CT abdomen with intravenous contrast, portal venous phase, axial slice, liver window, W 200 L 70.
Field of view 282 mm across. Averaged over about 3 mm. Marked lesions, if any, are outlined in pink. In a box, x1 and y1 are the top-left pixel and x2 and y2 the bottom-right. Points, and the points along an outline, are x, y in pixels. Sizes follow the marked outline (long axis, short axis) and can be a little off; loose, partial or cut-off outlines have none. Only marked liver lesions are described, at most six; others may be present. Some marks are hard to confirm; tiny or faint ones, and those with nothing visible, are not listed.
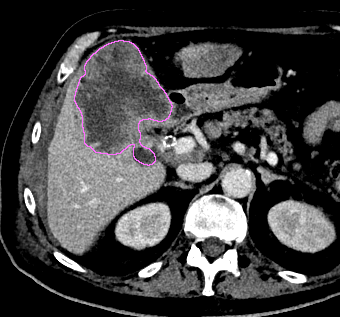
{"findings": "This slice shows a lobulated hypoattenuating, poorly enhancing mass in the liver, about 105 by 75 mm overall.", "appearance": "It is hypoattenuating to the liver parenchyma by about 55 HU (35 versus 90 HU). It may consist of adjoining lesions.", "impression": "Lobulated hypoattenuating, poorly enhancing mass in the liver, up to 10.5 cm here."}